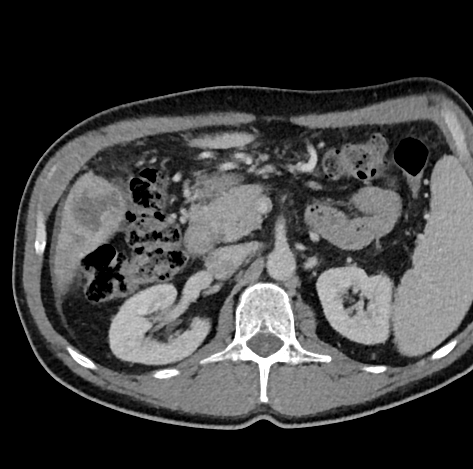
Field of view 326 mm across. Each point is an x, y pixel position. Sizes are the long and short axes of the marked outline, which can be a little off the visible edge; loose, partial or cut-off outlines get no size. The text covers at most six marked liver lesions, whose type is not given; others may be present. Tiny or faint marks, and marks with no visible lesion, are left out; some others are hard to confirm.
CT abdomen with intravenous contrast, portal venous phase, transverse slice, soft-tissue window, W 350 L 50.
On this image: This slice shows two marked areas that join into one lesion outside it. (1a) Hypoattenuating, poorly enhancing part, in the right liver lobe, at (89, 211). It is larger on the slices above. (1b) Hypoattenuating part, in the right lobe, at (79, 240). It is larger on the slices above. Part 1a measures about 40 HU against about 80 HU in the liver around it.